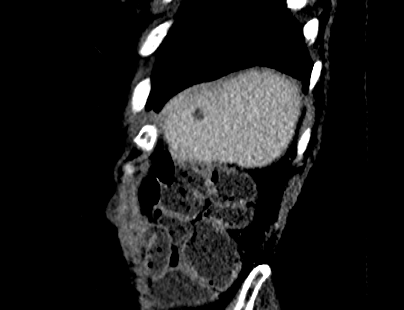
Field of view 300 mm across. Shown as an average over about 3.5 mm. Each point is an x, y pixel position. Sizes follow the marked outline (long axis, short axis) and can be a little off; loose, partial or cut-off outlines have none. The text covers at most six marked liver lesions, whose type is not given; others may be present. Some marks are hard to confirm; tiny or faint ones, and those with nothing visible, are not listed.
Portal venous abdominal CT, sagittal reformat, liver window.
On this image: A round hypoattenuating lesion is seen in the right hepatic lobe; it measures about 10 x 9 mm on this plane. It measures about 40 HU against about 100 HU in the liver around it. Its margin is well defined. Position: (198, 114).
Summary: Round hypoattenuating lesion in the right hepatic lobe, 1.0 cm on this plane.